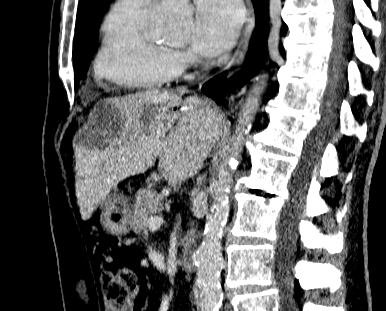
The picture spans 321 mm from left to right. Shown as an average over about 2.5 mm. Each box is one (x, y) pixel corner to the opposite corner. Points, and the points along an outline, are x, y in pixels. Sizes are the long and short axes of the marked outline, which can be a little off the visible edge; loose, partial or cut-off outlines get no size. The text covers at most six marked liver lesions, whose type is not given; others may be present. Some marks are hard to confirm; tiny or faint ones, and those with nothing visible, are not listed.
CT abdomen, sagittal reconstruction, liver window, W 200 L 60.
- Findings: One marked liver lesion appears as at least two separate parts on this plane. (1a) Hypoattenuating part, 47 by 34 mm, in the left liver lobe, abutting the liver capsule, outline 100,101 108,101 113,103 122,113 124,117 124,125 121,134 119,137 112,141 107,147 103,149 89,149 78,146 74,142 74,135 78,126 78,120 84,114 87,113 96,103. (1b) Hypoattenuating part, 26 by 14 mm, in the left lobe, outline 149,105 157,106 161,111 150,126 149,134 146,135 143,134 140,129 138,118 143,108.
- Appearance: Part 1a's attenuation is about 35 HU; the adjacent liver is about 80 HU.